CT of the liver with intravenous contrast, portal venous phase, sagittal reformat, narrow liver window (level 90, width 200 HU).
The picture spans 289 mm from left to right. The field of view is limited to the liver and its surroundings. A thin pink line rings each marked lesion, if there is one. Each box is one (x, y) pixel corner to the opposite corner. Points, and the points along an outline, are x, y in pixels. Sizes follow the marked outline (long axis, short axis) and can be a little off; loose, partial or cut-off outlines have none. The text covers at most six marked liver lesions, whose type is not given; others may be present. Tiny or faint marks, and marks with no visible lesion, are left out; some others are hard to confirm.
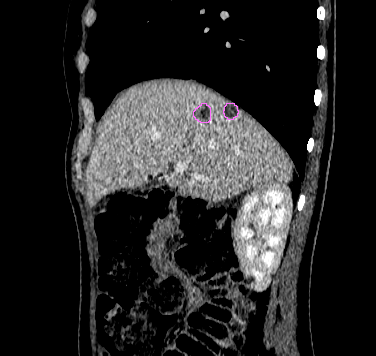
{"findings": "Two focal liver lesions are marked on this plane. (1) 14 by 13 mm round poorly enhancing, hypoattenuating lesion in the right lobe, at (202, 113). (2) Rounded hypoattenuating, poorly enhancing lesion, 12 by 10 mm, in the right lobe, subcapsular, at (230, 111).", "appearance": "Lesion 1 is hypoattenuating to the liver parenchyma by about 60 HU (50 versus 110 HU).", "impression": "Two liver lesions in the right lobe, the largest 1.4 cm on this plane."}